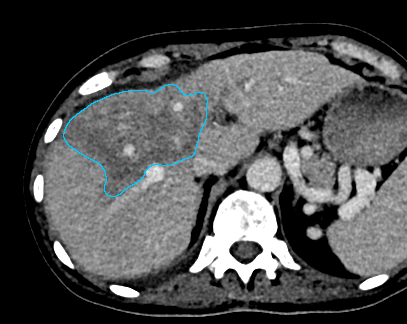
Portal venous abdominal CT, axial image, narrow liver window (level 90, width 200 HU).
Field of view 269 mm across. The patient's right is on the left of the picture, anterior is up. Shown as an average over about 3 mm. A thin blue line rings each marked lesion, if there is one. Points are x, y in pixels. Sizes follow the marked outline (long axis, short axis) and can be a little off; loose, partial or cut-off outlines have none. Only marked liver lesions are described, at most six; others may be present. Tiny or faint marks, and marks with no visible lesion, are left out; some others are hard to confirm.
Description: A hypoattenuating mass is seen mainly in the right lobe; it measures about 97 by 62 mm on this slice. It is hypoattenuating to the liver parenchyma by about 20 HU (75 versus 95 HU).
IMPRESSION: Hypoattenuating mass, 9.7 cm, mainly in the right lobe.